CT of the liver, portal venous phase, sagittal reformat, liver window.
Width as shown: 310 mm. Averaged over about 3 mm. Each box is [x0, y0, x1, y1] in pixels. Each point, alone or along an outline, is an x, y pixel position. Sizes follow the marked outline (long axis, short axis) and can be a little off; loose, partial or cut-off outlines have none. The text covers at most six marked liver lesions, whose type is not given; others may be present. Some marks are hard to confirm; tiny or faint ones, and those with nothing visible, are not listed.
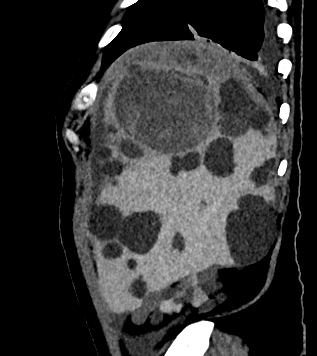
On this image: There are at least ten marked areas on this plane; they are parts of at least four liver lesions. (1a) Large hypoattenuating part in the right hepatic lobe, at (173, 112). (1b) Hypoattenuating part, 73 by 53 mm, in the right liver lobe, outline 94,204 112,205 123,216 128,216 134,212 143,212 149,210 157,213 160,218 160,226 156,240 152,247 145,253 137,253 124,247 119,256 113,258 105,257 103,253 103,244 93,237 87,228 88,211 90,207. (1c) Hypoattenuating part, 69 by 52 mm, in the right hepatic lobe, subcapsular, outline 244,196 262,197 265,202 273,202 277,210 275,214 275,227 277,231 275,239 272,241 269,250 267,250 264,255 251,262 237,262 231,255 229,244 225,238 225,226 227,223 228,214 238,208 237,200 242,199. (1d) Lobulated hypoattenuating part in the right liver lobe, anteriorly, 40 by 27 mm overall, outline 108,147 110,148 112,152 112,155 115,158 117,158 122,164 119,172 115,176 116,180 115,184 113,184 111,180 106,176 99,177 96,174 91,162 92,151 99,151 102,150 103,148. (1e) Hypoattenuating part, 27 by 22 mm, in the right lobe, posteriorly, outline 269,162 274,164 273,169 274,182 273,184 257,185 251,179 252,172 255,168 263,166. (1f) Slightly hypoattenuating part, in the right liver lobe, at (189, 57). Part 1a measures about 30 HU against about 65 HU in the liver around it. It could be a cluster of lesions or two adjacent lesions that have merged.
IMPRESSION: Multiple liver lesions in the right lobe. All are hypoattenuating to the liver.